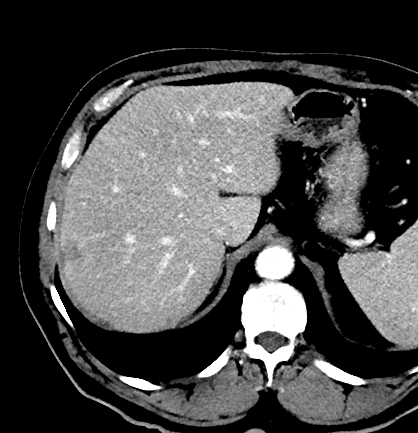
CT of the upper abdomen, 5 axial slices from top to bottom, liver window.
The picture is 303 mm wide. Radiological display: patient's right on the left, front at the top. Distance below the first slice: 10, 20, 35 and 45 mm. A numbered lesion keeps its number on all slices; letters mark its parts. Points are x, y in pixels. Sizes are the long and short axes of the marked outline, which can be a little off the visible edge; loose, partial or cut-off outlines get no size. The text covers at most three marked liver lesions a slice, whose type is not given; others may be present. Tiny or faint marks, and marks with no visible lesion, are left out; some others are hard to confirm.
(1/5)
(1) A mildly hypoattenuating lesion is seen in the right lobe. It is larger on the slices below. It is hypoattenuating to the liver parenchyma by about 15 HU (70 versus 85 HU). It lies at (71, 252).
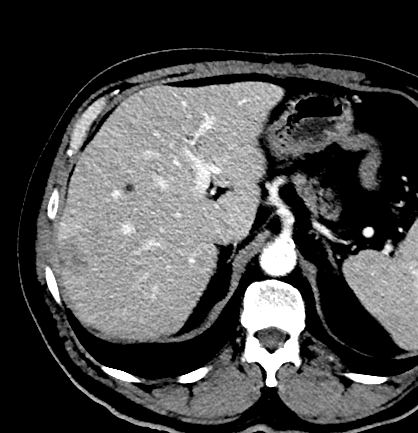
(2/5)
Two focal liver lesions are marked on this slice. (1) Slightly hypoattenuating focal lesion in the right hepatic lobe, at (73, 256). It is larger on the slices below. (2) Hypoattenuating lesion, 7 mm, in the right liver lobe, at (128, 188). Lesion 2 is too small to characterize. Lesion 1 is hypoattenuating to the liver parenchyma by about 15 HU (70 versus 85 HU).
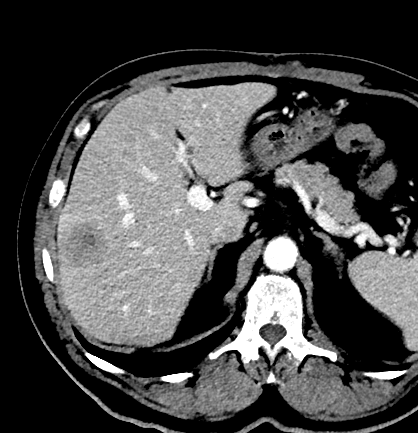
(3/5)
(1) A round hypoattenuating mass lesion is seen in the right liver lobe; it measures about 34 x 31 mm on this slice. It measures about 70 HU against about 90 HU in the liver around it.
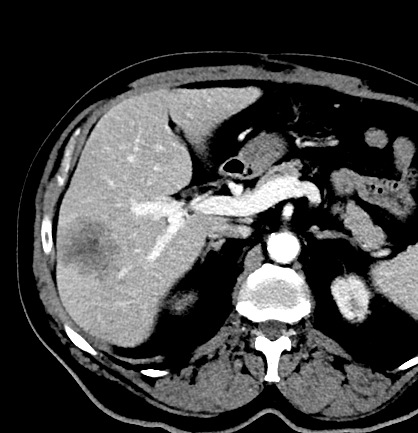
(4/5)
(1) Rounded hypoattenuating mass in the right liver lobe, about 48 x 41 mm. It measures about 65 HU against about 95 HU in the liver around it.
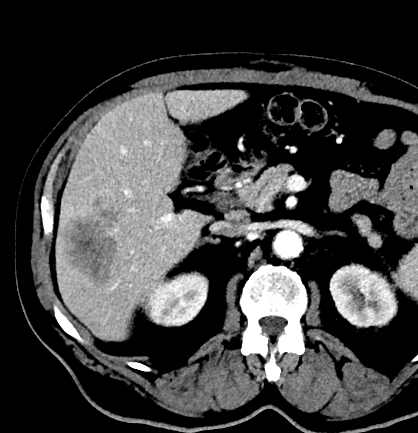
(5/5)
(1) A hypoattenuating mass lesion is seen in the right liver lobe; it measures about 62 x 40 mm on this slice. It measures about 60 HU against about 90 HU in the liver around it.
Impression: These slices show two marked liver lesions in the right lobe. The largest has a longest axial diameter of 62 mm over all slices, spans 65 mm from top to bottom and holds about 59 mL.